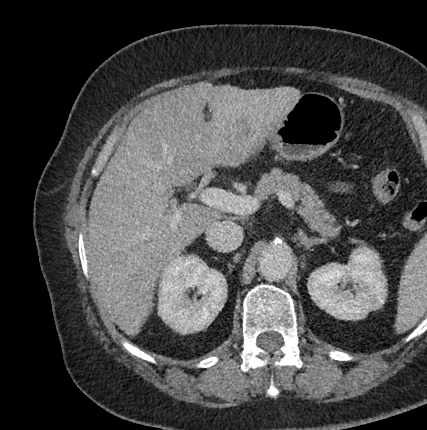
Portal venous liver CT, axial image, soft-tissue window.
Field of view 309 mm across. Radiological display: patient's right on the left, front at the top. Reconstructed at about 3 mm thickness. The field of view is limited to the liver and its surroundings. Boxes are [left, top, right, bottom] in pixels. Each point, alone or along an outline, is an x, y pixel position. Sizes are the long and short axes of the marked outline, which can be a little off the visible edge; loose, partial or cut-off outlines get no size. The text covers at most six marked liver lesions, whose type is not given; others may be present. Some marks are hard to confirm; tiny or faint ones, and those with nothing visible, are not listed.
Description: There is a hypoattenuating lesion in the left lobe. Its attenuation is about 65 HU; the adjacent liver is about 85 HU. Location on the image: (238, 129).
Summary: Hypoattenuating lesion in the left lobe.